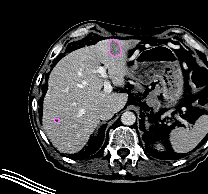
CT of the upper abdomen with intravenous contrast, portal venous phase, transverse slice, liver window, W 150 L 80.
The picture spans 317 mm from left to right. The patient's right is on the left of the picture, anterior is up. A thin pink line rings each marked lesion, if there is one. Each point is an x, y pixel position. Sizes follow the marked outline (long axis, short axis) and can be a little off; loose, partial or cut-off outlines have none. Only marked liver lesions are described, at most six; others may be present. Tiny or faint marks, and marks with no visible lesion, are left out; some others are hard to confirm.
Description: Two focal liver lesions are marked on this slice. (1) 24 by 16 mm hypoattenuating lesion in the left hepatic lobe, at (115, 50). (2) 6 mm hypoattenuating focal lesion in the right lobe, at (56, 120). Lesion 2 is too small to characterize. Lesion 1 is hypoattenuating to the liver parenchyma by about 20 HU (75 versus 95 HU).
Conclusion: Two liver lesions in both lobes, the largest 2.4 cm on this slice.